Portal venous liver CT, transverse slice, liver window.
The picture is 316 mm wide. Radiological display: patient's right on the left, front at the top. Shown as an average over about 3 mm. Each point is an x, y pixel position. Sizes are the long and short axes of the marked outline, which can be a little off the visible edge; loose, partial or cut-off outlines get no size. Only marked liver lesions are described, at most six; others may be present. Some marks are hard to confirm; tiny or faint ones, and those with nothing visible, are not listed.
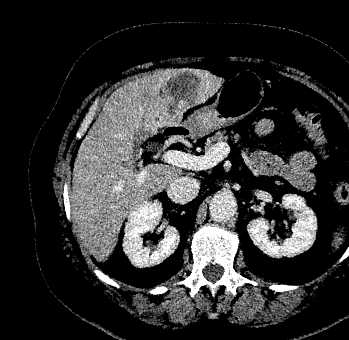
Findings: Two marked liver lesions are seen on this slice. (1) Hypoattenuating, poorly enhancing lesion, 43 by 32 mm, in the left hepatic lobe, at (183, 90). (2) Hypoattenuating lesion, in the liver, at (141, 132). It is larger on the slices below. Lesion 1's attenuation is about 40 HU; the adjacent liver is about 80 HU.
IMPRESSION: Two liver lesions, the largest 4.3 cm on this slice.